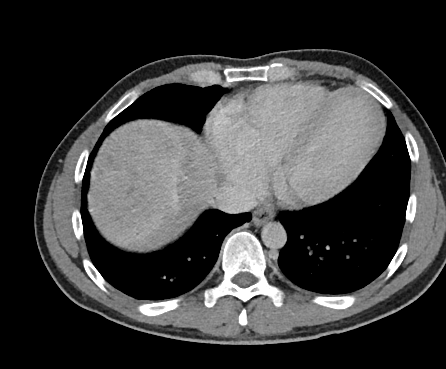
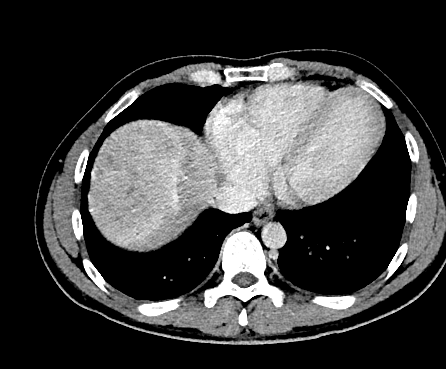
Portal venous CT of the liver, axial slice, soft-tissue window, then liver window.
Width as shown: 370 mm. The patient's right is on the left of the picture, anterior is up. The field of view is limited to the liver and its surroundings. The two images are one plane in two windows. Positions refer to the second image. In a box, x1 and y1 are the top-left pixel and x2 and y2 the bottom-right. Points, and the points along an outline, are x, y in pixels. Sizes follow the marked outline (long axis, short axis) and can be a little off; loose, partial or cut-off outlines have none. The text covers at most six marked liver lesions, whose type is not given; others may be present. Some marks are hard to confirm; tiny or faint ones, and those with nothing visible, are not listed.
On this image: An ovoid mass is seen mainly in the right lobe; it measures about 100 x 69 mm on this slice. It lies within x1=91 y1=125 x2=178 y2=241.
Impression: Ovoid mass mainly in the right lobe, up to 10.0 cm here.